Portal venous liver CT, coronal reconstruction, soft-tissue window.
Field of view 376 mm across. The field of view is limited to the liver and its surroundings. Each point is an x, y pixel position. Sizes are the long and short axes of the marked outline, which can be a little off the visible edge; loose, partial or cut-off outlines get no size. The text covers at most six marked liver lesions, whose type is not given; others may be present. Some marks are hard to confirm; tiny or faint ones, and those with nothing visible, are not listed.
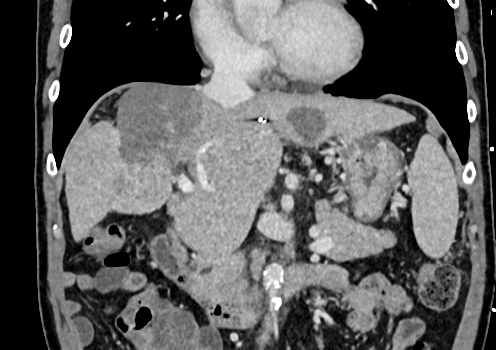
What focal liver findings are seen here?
This plane shows three marked areas, which belong to two liver lesions. (1a) 7.8 x 5.4 cm oval poorly enhancing, hypoattenuating part mostly in the right hepatic lobe, abutting the liver capsule, at (158, 121). (2) 3.0 x 2.6 cm hypoattenuating lesion in the left hepatic lobe, at (309, 122). (1b) Oval hypoattenuating part, 1.2 x 0.8 cm, in the right lobe, at (119, 184).
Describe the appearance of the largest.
Part 1a is hypoattenuating to the liver parenchyma by about 50 HU (50 versus 100 HU).